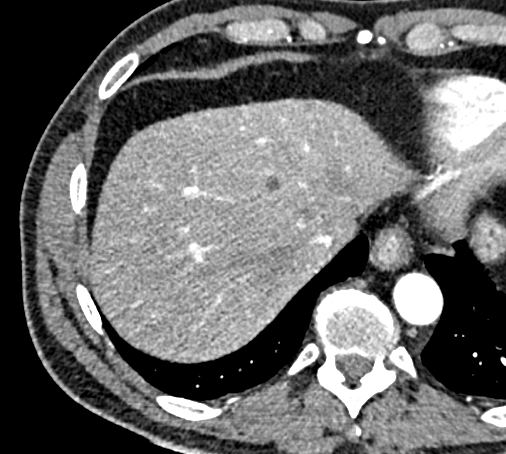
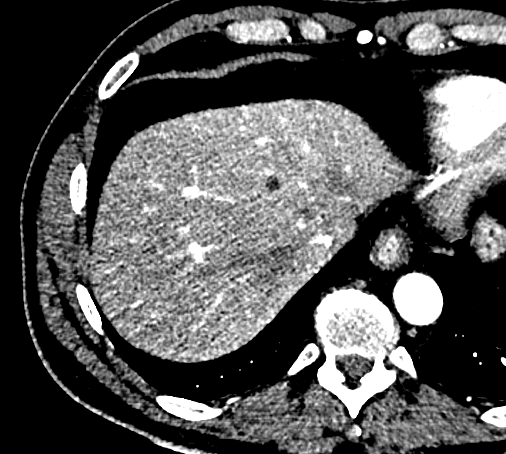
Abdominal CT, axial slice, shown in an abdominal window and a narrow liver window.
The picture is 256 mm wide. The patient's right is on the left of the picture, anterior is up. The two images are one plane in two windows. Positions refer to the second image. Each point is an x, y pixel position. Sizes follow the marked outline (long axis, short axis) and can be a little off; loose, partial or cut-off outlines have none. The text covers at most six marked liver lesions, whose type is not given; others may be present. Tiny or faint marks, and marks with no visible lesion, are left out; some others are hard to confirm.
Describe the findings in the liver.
A hypoattenuating lesion is seen in the liver; it measures about 7 mm on this slice. It is too small to characterize.
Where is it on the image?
Position: (272, 183).